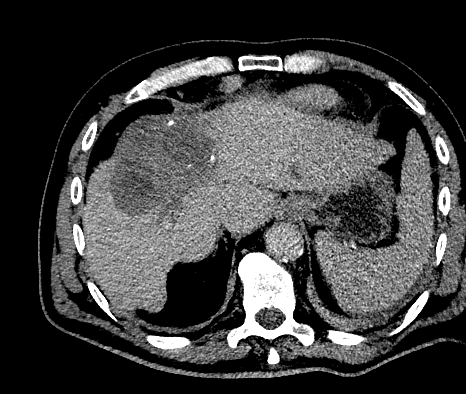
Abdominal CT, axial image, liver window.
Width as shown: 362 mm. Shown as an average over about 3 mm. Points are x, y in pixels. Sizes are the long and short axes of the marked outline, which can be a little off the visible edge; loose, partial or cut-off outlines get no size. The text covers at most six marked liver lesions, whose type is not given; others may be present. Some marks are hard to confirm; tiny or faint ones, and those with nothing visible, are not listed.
- Findings: Two marked liver lesions are seen on this slice. (1) Ovoid hypoattenuating lesion, 9.7 x 7.0 cm, mainly in the right lobe, at (162, 159). (2) Hypoattenuating lesion, 1.1 x 0.7 cm, in the left lobe, at (294, 170).
- Appearance: Lesion 1 is hypoattenuating to the liver parenchyma by about 25 HU (45 versus 70 HU).
- Impression: Multiple liver lesions in both lobes, up to 9.7 cm here.